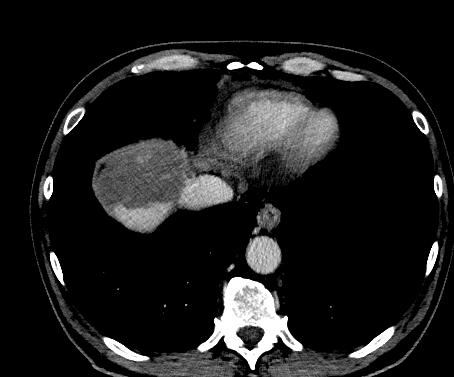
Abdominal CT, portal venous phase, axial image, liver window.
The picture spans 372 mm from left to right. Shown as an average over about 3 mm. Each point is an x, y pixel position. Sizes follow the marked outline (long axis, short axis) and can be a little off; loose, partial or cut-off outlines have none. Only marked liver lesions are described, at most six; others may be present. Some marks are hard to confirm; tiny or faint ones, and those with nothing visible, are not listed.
There is a large poorly enhancing, hypoattenuating mass mainly in the right lobe. It measures about 55 HU against about 105 HU in the liver around it. It lies at (156, 176).